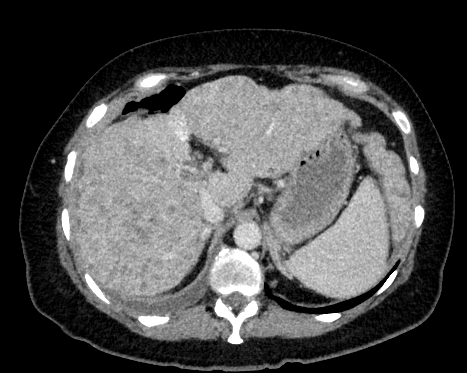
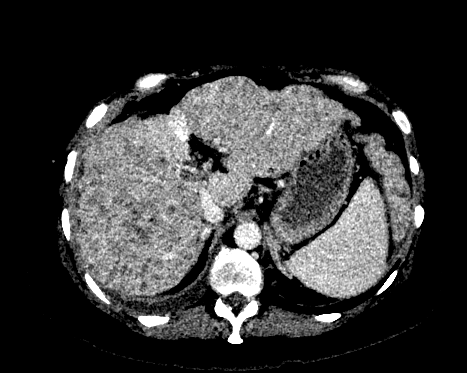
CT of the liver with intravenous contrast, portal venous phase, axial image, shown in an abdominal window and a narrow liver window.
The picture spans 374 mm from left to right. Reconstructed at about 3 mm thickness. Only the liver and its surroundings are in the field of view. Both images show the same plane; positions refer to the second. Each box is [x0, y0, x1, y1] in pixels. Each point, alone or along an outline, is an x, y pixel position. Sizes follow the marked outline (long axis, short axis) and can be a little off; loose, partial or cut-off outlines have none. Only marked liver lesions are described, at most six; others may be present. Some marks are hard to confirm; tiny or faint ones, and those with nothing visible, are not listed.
On this image: There are at least four marked areas on this slice; they are parts of at least three liver lesions. (1a) Large heterogeneously enhancing part in the right hepatic lobe, at (133, 275). (1b) Part, mainly in the right lobe, at (138, 156). (2) Slightly hypoattenuating lesion, in the left hepatic lobe, at (229, 85). (3) Hypoattenuating lesion, in the left lobe, at (296, 90). It is larger on the slices below. Part 1a could be a cluster of lesions or two adjacent lesions that have merged.
Conclusion: Multiple liver lesions in both lobes.